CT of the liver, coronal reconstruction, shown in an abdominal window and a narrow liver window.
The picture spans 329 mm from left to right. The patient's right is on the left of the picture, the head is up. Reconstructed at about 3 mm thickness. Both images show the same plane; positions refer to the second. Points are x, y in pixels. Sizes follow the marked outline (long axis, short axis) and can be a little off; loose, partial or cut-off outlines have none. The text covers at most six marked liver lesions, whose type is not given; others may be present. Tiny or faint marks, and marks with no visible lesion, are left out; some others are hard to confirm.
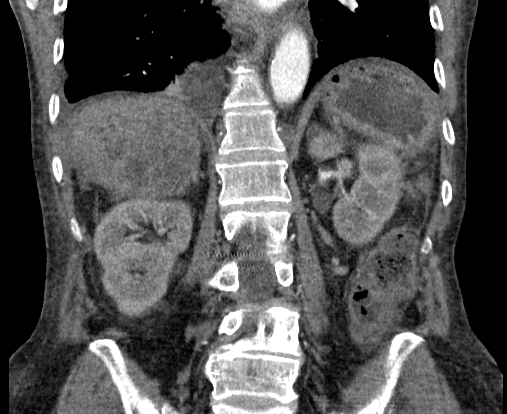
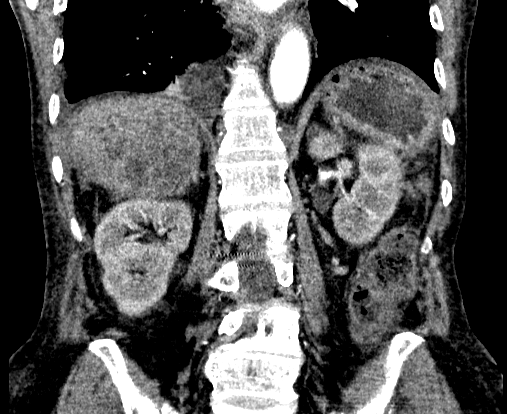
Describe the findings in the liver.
There is an ovoid lesion in the right liver lobe, measuring about 6.1 x 4.4 cm.